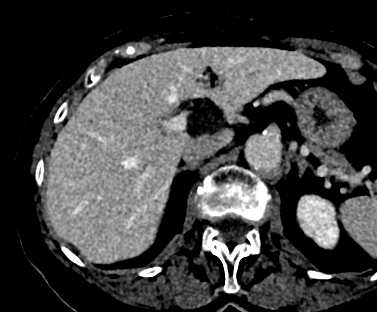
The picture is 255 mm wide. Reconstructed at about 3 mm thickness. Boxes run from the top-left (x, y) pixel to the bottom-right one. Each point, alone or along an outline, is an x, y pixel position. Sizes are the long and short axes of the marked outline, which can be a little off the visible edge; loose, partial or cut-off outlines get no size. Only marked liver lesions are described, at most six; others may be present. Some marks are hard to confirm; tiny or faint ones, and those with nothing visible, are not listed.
Liver CT, portal venous phase, axial slice, liver window, W 180 L 100.
Findings: An ovoid hypoattenuating lesion is seen in the liver; it measures about 27 by 20 mm on this slice. It is hypoattenuating to the liver parenchyma by about 90 HU (15 versus 105 HU). Its margin is well defined. Outline: 204,106 215,106 219,108 225,118 225,126 214,134 201,134 194,136 188,130 189,121 192,116.
Impression: Ovoid hypoattenuating lesion in the liver, up to 2.7 cm here.